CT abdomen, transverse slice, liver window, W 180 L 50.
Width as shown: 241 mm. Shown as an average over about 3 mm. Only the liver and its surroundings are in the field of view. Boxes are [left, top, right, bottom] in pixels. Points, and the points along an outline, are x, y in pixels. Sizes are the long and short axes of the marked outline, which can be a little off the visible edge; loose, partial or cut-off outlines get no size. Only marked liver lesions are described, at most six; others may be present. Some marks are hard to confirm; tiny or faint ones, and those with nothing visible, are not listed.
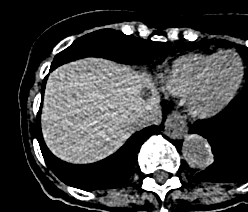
{"findings": "This slice shows a round hypoattenuating focal lesion in the liver, about 12 by 12 mm.", "appearance": "Its attenuation is about 20 HU; the adjacent liver is about 70 HU.", "position": "[140, 87, 151, 99].", "impression": "Round hypoattenuating focal lesion in the liver, up to 1.2 cm here."}